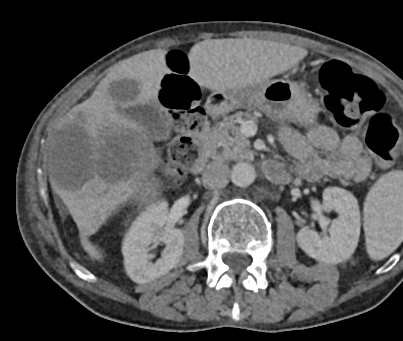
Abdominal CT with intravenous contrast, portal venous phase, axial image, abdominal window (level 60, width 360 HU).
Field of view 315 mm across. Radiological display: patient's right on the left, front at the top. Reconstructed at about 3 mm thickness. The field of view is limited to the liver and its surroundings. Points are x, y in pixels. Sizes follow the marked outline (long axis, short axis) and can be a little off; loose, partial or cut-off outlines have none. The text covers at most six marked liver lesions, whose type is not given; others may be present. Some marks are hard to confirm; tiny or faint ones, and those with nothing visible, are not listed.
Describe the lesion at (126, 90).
Hypoattenuating, poorly enhancing focal lesion mostly in the right hepatic lobe, about 26 x 20 mm. Its attenuation is about 35 HU; the adjacent liver is about 85 HU.
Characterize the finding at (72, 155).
Poorly enhancing, hypoattenuating mass in the right lobe, about 98 x 60 mm overall. It is hypoattenuating to the liver parenchyma by about 45 HU (35 versus 80 HU). It may consist of adjoining lesions.